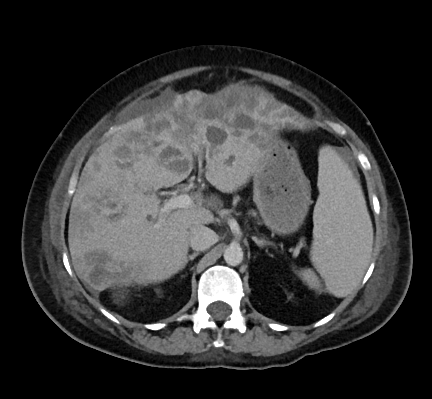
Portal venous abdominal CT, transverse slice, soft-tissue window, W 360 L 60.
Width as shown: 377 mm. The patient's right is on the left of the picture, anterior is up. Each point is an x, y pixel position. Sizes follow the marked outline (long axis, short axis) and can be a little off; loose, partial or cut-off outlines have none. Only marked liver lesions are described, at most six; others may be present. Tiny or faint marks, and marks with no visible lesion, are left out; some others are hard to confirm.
Description: There are at least seven marked areas on this slice; they are parts of at least three liver lesions. (1a) Large hypoattenuating part, mostly in the left hepatic lobe, at (168, 130). (1b) Hypoattenuating, poorly enhancing part, in the right hepatic lobe, toward the back, abutting the liver capsule, at (99, 270). (1c) Hypoattenuating part, 39 x 24 mm, in the right hepatic lobe, at (107, 202). (1d) Hypoattenuating part, 19 x 19 mm, in the left hepatic lobe, at (216, 136). (2) Oval hypoattenuating lesion, 11 x 7 mm, in the left hepatic lobe, at (229, 161). (3) 8 x 6 mm hypoattenuating lesion in the right lobe, at (96, 166). At this size, lesion 3 is too small to characterize. Part 1a is hypoattenuating to the liver parenchyma by about 30 HU (50 versus 80 HU). It is partially enhancing, ranging from about 25 to 85 HU. It could be a cluster of lesions or two adjacent lesions that have merged.
Summary: Multiple liver lesions in both lobes. All are hypoattenuating to the liver.